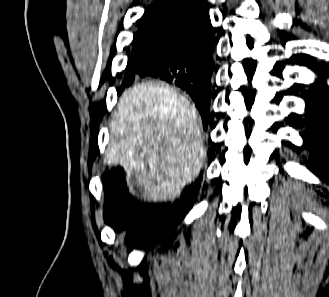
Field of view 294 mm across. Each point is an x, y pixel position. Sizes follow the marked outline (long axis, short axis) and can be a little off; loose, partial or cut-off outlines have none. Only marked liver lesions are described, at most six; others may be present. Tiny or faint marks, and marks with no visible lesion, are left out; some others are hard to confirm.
Portal venous abdominal CT, coronal reformatted image, liver window, W 150 L 60.
This plane shows a large lobulated mass with heterogeneous contrast enhancement in the right liver lobe, subcapsular. It could be a cluster of lesions or two adjacent lesions that have merged. Position: (168, 157).